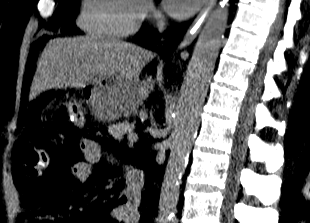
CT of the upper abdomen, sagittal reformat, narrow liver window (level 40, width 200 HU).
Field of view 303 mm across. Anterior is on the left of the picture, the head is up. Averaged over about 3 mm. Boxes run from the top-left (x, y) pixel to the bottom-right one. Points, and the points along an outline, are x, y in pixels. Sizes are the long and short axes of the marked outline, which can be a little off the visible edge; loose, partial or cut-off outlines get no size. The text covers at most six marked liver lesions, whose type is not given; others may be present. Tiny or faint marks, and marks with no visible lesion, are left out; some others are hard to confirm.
On this image: There is a focal lesion in the left liver lobe, abutting the liver capsule. Location on the image: (114, 94).
Summary: Focal lesion in the left liver lobe on this plane.